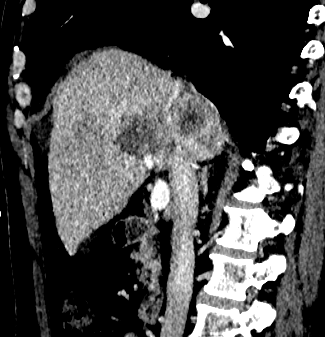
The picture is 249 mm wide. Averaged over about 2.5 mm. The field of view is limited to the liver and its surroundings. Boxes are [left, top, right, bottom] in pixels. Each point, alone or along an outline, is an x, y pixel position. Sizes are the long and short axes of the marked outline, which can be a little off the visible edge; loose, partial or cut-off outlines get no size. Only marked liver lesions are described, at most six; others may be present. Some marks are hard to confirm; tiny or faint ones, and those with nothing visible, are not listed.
CT abdomen, portal venous phase, sagittal reformatted image, liver window, W 180 L 80.
On this image: This plane shows three marked areas, which belong to two liver lesions. (1a) Hypoattenuating part, in the liver, at (141, 136). (2) 2.8 x 2.2 cm hypoattenuating lesion in the liver, outline 189,99 195,100 200,104 203,109 204,120 196,132 191,134 182,134 180,133 178,128 178,107 182,102. (1b) Hypoattenuating part, in the liver, at (211, 142). Part 1a measures about 60 HU against about 100 HU in the liver around it. It enhances only in part, measuring from about 35 to 100 HU.
Summary: Multiple liver lesions. All are hypoattenuating to the liver.